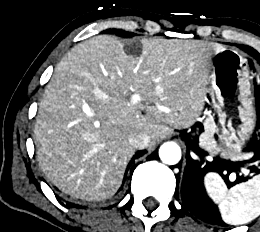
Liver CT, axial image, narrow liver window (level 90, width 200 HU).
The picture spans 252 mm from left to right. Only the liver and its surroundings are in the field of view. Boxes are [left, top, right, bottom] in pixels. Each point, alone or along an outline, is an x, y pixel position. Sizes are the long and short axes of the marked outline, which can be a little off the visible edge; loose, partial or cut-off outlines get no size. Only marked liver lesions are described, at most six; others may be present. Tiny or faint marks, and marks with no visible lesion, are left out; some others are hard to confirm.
- Findings: Round hypoattenuating lesion in the left hepatic lobe, about 19 x 18 mm.
- Appearance: Its attenuation is about 50 HU; the adjacent liver is about 120 HU. It is well circumscribed.
- Position: Its bounding box is [124, 39, 142, 56].
- Impression: Round hypoattenuating lesion, 1.9 cm, in the left hepatic lobe.